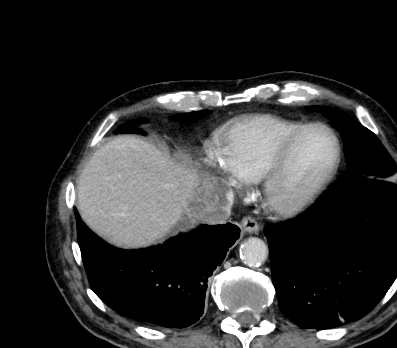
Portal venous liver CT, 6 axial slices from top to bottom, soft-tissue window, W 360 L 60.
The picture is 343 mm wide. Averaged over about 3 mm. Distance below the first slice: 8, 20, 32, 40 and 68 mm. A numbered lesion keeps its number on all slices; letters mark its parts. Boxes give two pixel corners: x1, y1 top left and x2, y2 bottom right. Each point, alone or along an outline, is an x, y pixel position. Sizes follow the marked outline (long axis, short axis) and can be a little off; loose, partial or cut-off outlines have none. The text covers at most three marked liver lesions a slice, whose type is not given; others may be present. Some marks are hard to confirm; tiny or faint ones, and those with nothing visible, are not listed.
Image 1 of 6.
(1) A hypoattenuating lesion is seen in the liver. It is larger on the slices below. It measures about 65 HU against about 100 HU in the liver around it. Position: (209, 194).
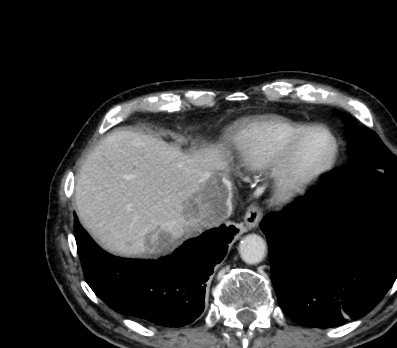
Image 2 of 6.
This slice shows two marked areas that join into one lesion outside it. (1a) Hypoattenuating part, in the liver, subcapsular, at (204, 210). (1b) 26 x 22 mm round hypoattenuating part in the right hepatic lobe, toward the back, abutting the liver capsule, within x1=144 y1=230 x2=172 y2=256. Part 1a measures about 60 HU against about 110 HU in the liver around it.
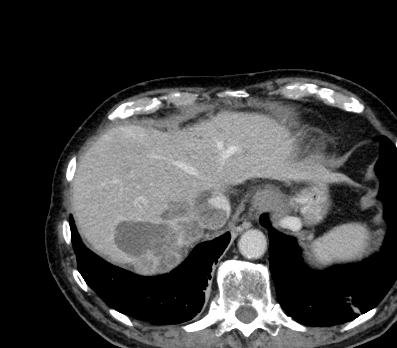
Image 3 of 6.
(1) A large hypoattenuating lesion is seen mostly in the right hepatic lobe. Its attenuation is about 60 HU; the adjacent liver is about 110 HU. It is partially enhancing, ranging from about 35 to 95 HU. Position: (150, 243).
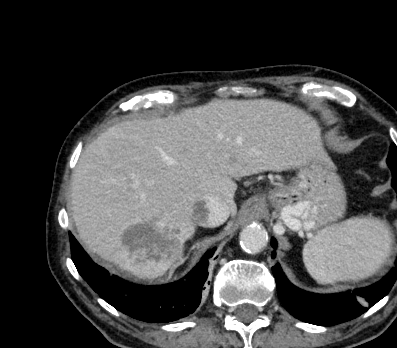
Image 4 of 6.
This slice shows two marked areas that join into one lesion outside it. (1a) 51 x 35 mm hypoattenuating, poorly enhancing part in the right liver lobe, posteriorly, within x1=122 y1=223 x2=179 y2=262. (1b) 18 x 12 mm ovoid hypoattenuating, poorly enhancing part in the liver, within x1=193 y1=202 x2=206 y2=221. Part 1a measures about 60 HU against about 115 HU in the liver around it.
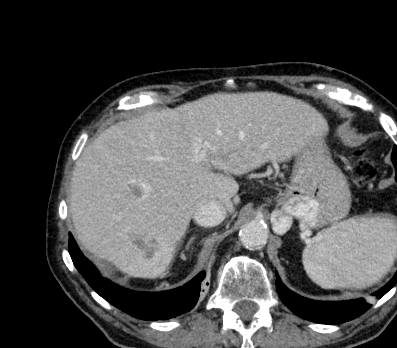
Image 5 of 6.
(1) This slice shows an oval hypoattenuating lesion in the right hepatic lobe, toward the back. This slice passes near its lower end. It is hypoattenuating to the liver parenchyma by about 45 HU (75 versus 120 HU). Position: (148, 247).
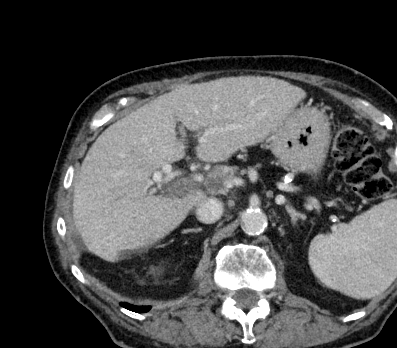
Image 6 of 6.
No marked lesion here. Liver attenuation is about 115 HU.
Summary: Marked liver lesions in the right lobe; areas that are separate on one slice join above or below it.